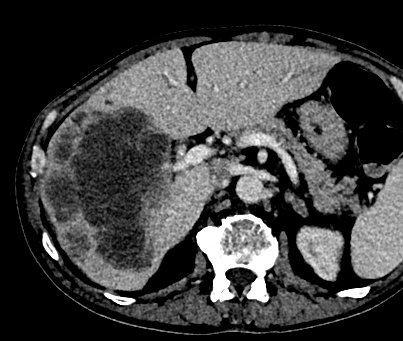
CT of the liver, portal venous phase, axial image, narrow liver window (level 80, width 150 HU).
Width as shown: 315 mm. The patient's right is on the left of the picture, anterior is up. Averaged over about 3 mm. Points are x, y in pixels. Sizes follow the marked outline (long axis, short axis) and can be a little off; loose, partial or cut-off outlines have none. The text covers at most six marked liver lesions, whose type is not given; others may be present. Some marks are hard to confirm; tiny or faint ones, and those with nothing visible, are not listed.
This slice shows two marked areas that join into one lesion outside it. (1a) 13.4 x 10.9 cm hypoattenuating, poorly enhancing part mostly in the right hepatic lobe, at (112, 172). (1b) Hypoattenuating part, 2.2 x 1.8 cm, in the right liver lobe, toward the back, at (78, 244). Part 1a's attenuation is about 35 HU; the adjacent liver is about 85 HU.